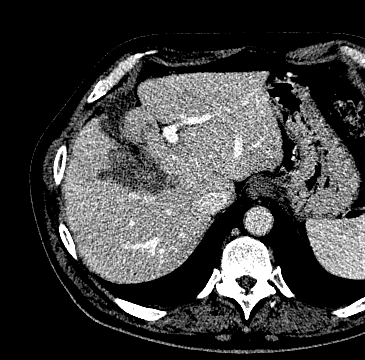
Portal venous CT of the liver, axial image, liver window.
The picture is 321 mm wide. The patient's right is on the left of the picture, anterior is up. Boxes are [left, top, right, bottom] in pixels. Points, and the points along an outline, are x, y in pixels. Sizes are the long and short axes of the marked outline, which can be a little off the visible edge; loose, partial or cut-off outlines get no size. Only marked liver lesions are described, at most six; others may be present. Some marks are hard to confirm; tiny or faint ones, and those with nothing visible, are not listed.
One marked liver lesion appears as two separate parts on this slice. (1a) Lobulated hypoattenuating, poorly enhancing part in the right lobe, 70 x 44 mm overall, outline 139,140 145,142 144,150 146,155 176,183 174,187 165,187 160,192 151,193 143,189 132,190 111,179 100,179 97,176 101,170 108,167 110,151 120,145 126,146 136,157 140,158 142,156 141,153 135,144. (1b) Hypoattenuating part, 5 mm, in the liver, outline 148,123 151,125 150,128 147,128 146,126. Part 1a measures about 50 HU against about 95 HU in the liver around it. Its outline is notched, as when neighboring lesions touch.